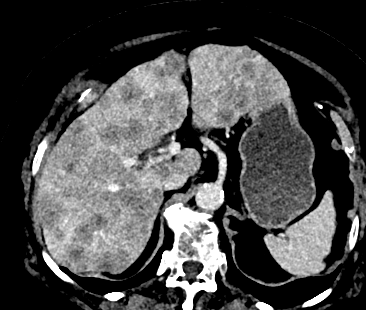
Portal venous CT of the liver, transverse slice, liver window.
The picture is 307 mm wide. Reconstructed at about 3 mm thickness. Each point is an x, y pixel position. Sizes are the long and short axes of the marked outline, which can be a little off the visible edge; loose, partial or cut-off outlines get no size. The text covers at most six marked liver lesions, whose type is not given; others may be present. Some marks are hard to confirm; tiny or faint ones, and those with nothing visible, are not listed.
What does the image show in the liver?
There are at least ten marked areas on this slice; they are parts of at least five liver lesions. (1a) Large hypoattenuating part mainly in the right lobe, at (133, 210). (1b) Large lobulated mildly hypoattenuating part, in the left lobe, at (244, 85). (1c) Large lobulated hypoattenuating part mostly in the left hepatic lobe, at (164, 107). (1d) 3.7 x 1.9 cm hypoattenuating part in the liver, at (113, 133). (2) 2.6 x 2.1 cm hypoattenuating focal lesion in the left hepatic lobe, at (170, 65). (3a) Hypoattenuating part, 2.4 x 1.6 cm, in the right hepatic lobe, posteriorly, at (52, 210).
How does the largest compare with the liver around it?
Part 1a measures about 75 HU against about 100 HU in the liver around it. It may consist of adjoining lesions.